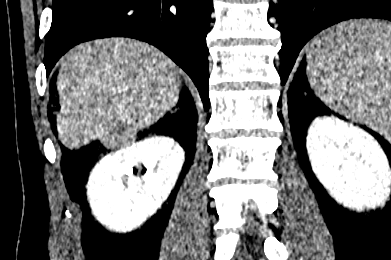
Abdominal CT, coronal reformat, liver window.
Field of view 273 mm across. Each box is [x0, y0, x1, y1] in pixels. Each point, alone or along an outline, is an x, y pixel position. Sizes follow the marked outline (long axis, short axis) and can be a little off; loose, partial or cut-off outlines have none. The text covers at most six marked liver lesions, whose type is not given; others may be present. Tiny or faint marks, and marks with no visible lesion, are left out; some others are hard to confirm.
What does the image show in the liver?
A slightly hypoattenuating focal lesion is seen in the right lobe; it measures about 2.6 x 2.0 cm on this plane.
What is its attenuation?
It is hypoattenuating to the liver parenchyma by about 15 HU (80 versus 95 HU).
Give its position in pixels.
It lies within [101, 122, 133, 148].